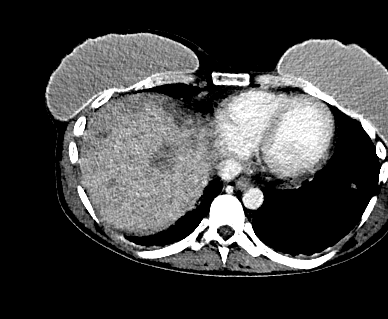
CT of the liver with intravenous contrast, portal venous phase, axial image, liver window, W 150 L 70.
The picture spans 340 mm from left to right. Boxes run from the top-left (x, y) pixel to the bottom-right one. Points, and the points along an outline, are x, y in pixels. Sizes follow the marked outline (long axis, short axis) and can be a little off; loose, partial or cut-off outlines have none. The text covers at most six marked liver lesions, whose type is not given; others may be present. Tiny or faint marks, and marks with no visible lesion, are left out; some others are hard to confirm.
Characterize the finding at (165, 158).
Hypoattenuating lesion mainly in the right lobe, about 29 x 23 mm. Its attenuation is about 65 HU; the adjacent liver is about 85 HU.
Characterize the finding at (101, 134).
Ovoid hypoattenuating focal lesion in the right liver lobe, about 10 x 7 mm. Its attenuation is about 50 HU; the adjacent liver is about 80 HU.
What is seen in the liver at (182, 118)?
Hypoattenuating, poorly enhancing mass lesion in the liver. This slice passes near its upper end. Its attenuation is about 45 HU; the adjacent liver is about 80 HU.